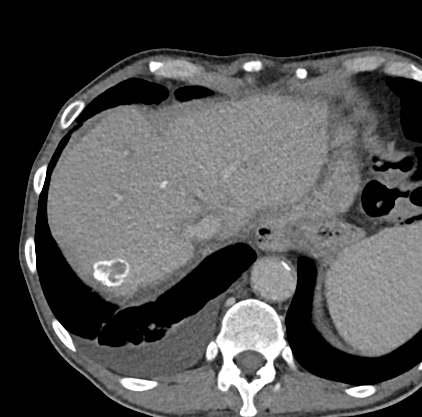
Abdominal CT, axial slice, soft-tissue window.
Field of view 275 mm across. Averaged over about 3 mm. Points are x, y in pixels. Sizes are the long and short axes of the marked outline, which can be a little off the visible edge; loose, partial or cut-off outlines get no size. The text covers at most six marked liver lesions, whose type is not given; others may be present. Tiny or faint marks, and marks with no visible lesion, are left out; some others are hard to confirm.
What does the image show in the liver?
Hyperattenuating lesion in the right liver lobe, posteriorly, about 2.2 x 1.7 cm.
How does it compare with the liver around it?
It is hyperattenuating to the liver parenchyma by about 35 HU (115 versus 80 HU).